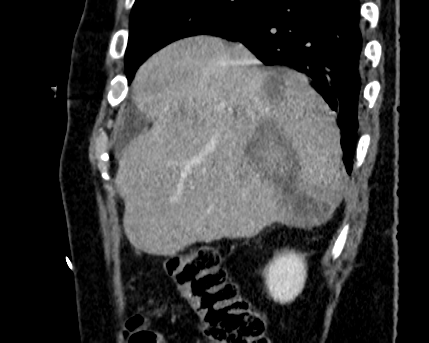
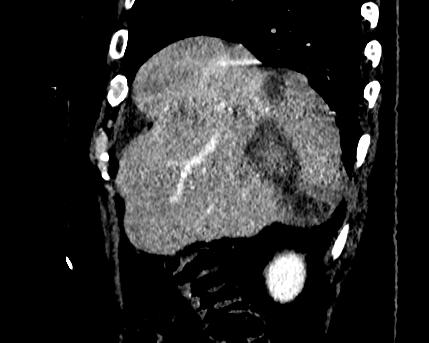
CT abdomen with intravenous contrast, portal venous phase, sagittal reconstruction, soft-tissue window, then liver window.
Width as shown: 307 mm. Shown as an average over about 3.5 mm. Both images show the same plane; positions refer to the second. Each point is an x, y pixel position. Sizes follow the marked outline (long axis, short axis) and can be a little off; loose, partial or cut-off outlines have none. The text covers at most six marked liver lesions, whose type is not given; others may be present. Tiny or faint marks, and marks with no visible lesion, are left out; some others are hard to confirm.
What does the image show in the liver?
Three focal liver lesions are marked on this plane. (1) Hypoattenuating mass in the right lobe, 84 x 38 mm overall, at (269, 152). (2) 28 x 18 mm oval poorly enhancing, hypoattenuating lesion in the right liver lobe, toward the back, subcapsular, at (274, 87). (3) Slightly hypoattenuating lesion in the right liver lobe, at (188, 117).
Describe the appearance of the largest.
Lesion 1 is hypoattenuating to the liver parenchyma by about 40 HU (45 versus 85 HU). It is partially enhancing, ranging from about 15 to 70 HU. Its outline is notched, as when neighboring lesions touch.